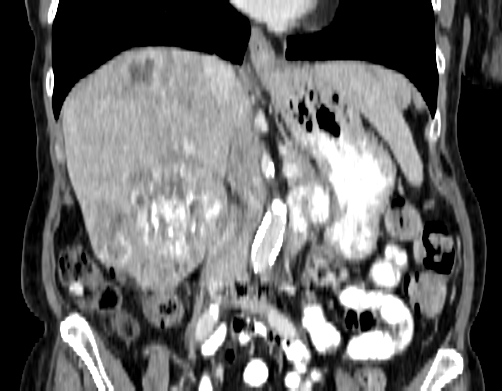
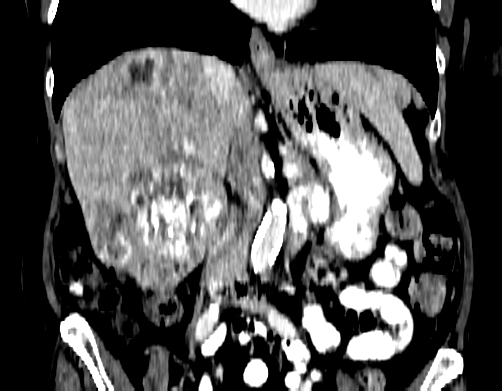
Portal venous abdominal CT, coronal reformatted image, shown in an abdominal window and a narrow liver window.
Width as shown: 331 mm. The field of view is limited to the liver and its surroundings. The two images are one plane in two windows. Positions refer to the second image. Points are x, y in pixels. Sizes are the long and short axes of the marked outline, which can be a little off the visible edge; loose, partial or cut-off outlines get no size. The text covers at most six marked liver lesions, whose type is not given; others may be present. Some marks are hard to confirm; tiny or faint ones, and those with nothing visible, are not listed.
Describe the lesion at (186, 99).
Hypoattenuating lesion in the liver. Its attenuation is about 95 HU; the adjacent liver is about 120 HU.
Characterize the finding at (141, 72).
Lesion with heterogeneous enhancement mostly in the right hepatic lobe. It ranges from about 45 to 145 HU.
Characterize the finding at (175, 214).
Heterogeneously enhancing mass mainly in the right lobe, about 95 by 85 mm overall. It ranges from about 75 to 215 HU. Its outline is notched, as when neighboring lesions touch.